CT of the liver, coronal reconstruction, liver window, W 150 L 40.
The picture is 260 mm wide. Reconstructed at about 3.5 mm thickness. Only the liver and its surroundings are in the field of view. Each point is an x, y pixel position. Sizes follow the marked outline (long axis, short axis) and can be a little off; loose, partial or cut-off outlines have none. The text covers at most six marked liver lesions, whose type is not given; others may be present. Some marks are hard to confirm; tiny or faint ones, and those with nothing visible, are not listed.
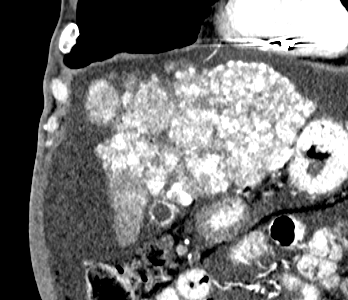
- Findings: Large hyperattenuating lesion mostly in the left hepatic lobe.
- Appearance: Its attenuation is about 80 HU; the adjacent liver is about 20 HU. It is heterogeneous.
- Position: (172, 139).
- Impression: Large hyperattenuating lesion mostly in the left hepatic lobe.